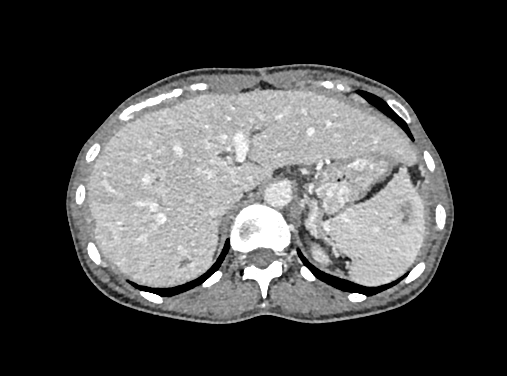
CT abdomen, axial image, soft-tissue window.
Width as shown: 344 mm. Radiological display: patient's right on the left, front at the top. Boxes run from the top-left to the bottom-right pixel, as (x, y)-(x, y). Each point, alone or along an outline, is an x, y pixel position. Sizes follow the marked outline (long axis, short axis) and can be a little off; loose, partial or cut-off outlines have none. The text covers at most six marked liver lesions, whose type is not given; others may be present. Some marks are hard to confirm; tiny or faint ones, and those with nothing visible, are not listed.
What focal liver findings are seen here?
There is a hypoattenuating focal lesion in the right hepatic lobe, posteriorly, measuring about 0.6 cm. It is too small to characterize.
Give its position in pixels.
Its bounding box is (181, 259)-(188, 266).